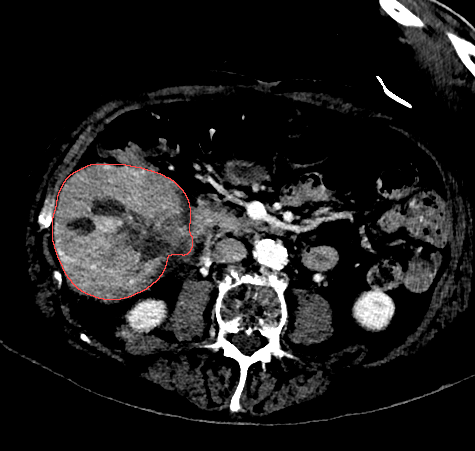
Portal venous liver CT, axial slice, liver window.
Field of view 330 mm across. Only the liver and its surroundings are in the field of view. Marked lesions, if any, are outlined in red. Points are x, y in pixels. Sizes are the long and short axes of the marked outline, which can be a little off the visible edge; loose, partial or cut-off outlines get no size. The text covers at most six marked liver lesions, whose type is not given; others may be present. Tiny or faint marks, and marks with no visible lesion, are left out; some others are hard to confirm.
{"findings": "There is a round lesion mostly in the right hepatic lobe, abutting the liver capsule, measuring about 99 x 95 mm.", "appearance": "It is partially enhancing, ranging from about 30 to 100 HU.", "impression": "Round lesion mostly in the right hepatic lobe, 9.9 cm on this slice."}